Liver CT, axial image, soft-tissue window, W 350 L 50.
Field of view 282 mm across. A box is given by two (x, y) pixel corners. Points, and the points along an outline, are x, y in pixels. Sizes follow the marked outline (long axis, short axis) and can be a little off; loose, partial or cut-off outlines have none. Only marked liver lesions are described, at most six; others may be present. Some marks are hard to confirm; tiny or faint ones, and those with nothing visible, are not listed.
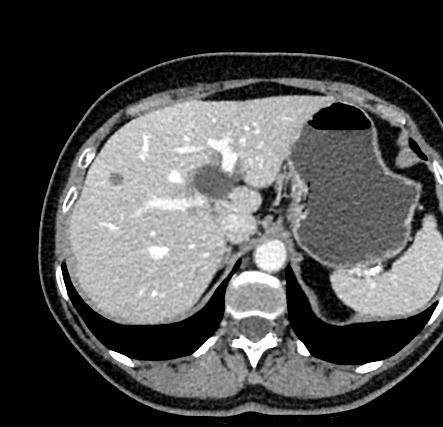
Two focal liver lesions are marked on this slice. (1) Hypoattenuating focal lesion, in the liver, at (212, 181). (2) 9 mm hypoattenuating lesion in the right hepatic lobe, outline (114, 173) (121, 175) (123, 178) (120, 185) (113, 185) (111, 183) (110, 176). Lesion 1 is hypoattenuating to the liver parenchyma by about 110 HU (20 versus 130 HU). Its margin is well defined.